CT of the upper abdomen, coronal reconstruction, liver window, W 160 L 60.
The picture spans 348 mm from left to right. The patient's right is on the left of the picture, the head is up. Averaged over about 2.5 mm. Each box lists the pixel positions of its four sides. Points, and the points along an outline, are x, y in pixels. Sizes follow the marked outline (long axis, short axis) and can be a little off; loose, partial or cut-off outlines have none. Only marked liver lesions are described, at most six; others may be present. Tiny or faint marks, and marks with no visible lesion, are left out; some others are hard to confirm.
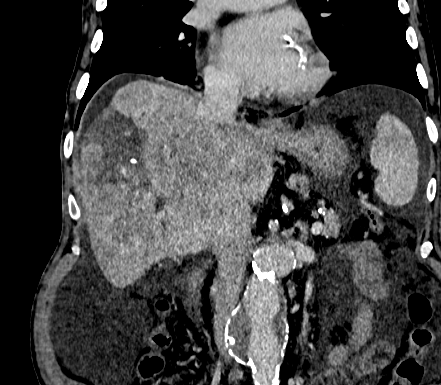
Findings: A large hypoattenuating lesion is seen in the right liver lobe. It measures about 45 HU against about 65 HU in the liver around it. Location on the image: (112, 146).
Impression: Large hypoattenuating lesion in the right liver lobe.